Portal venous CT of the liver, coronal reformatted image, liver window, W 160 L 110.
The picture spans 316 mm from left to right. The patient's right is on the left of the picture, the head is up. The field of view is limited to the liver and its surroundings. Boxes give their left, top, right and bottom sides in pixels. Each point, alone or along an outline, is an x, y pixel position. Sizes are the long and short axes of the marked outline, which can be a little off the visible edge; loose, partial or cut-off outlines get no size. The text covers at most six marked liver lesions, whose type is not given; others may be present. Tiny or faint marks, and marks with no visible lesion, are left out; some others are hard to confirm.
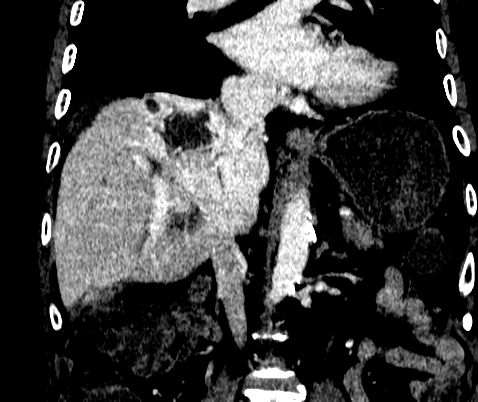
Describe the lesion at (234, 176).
Large hyperattenuating lesion in the liver.
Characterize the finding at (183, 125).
Hypoattenuating lesion mainly in the right lobe, subcapsular. It is hypoattenuating to the liver parenchyma by about 75 HU (60 versus 135 HU). It enhances only in part.